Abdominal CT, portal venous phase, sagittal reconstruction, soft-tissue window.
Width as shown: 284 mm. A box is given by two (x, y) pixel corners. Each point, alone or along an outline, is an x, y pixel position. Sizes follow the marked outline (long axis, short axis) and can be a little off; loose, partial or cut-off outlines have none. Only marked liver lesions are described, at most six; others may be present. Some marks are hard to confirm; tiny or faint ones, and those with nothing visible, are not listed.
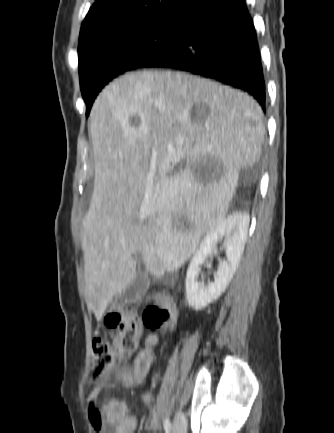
Findings: This plane shows at least five marked liver lesions. (1) 3.3 x 3.0 cm rounded hypoattenuating, poorly enhancing mass in the right hepatic lobe, outline (196, 155) (217, 155) (218, 159) (222, 159) (225, 166) (224, 179) (222, 179) (221, 182) (210, 182) (209, 186) (201, 186) (200, 182) (195, 182) (195, 180) (193, 179) (192, 173) (190, 172) (189, 162) (191, 161) (191, 159) (195, 159). (2) Rounded hypoattenuating lesion, 2.5 x 2.1 cm, in the right lobe, outline (180, 208) (184, 208) (185, 211) (189, 211) (189, 214) (192, 215) (192, 217) (194, 218) (194, 221) (196, 222) (195, 232) (173, 232) (173, 229) (171, 228) (170, 224) (170, 218) (171, 215) (173, 214) (173, 211) (179, 211). (3) Lesion with heterogeneous enhancement, 2.7 x 2.2 cm, in the liver, outline (119, 113) (144, 113) (144, 115) (147, 116) (147, 126) (145, 127) (144, 133) (127, 133) (126, 127) (122, 126) (122, 123) (119, 122) (118, 119). (4) 2.2 x 1.8 cm hypoattenuating, poorly enhancing focal lesion in the right lobe, outline (192, 102) (208, 102) (208, 105) (211, 106) (210, 115) (207, 116) (207, 119) (205, 120) (205, 122) (201, 123) (201, 126) (198, 126) (197, 122) (192, 122) (192, 120) (190, 119) (189, 109) (191, 108). (5) Hypoattenuating lesion, in the right liver lobe, toward the back, at (251, 122). Lesion 1's attenuation is about 45 HU; the adjacent liver is about 110 HU.
IMPRESSION: Multiple liver lesions, up to 3.3 cm here.